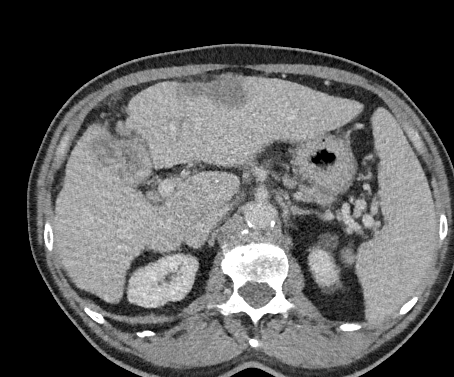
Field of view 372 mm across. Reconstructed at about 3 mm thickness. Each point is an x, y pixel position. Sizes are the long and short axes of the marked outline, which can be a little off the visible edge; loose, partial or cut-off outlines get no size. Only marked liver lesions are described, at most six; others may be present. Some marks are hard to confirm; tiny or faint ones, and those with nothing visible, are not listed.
CT of the upper abdomen with intravenous contrast, portal venous phase, axial image, soft-tissue window, W 400 L 40.
- Findings: One marked liver lesion appears as two separate parts on this slice. (1a) Lobulated hypoattenuating part in the right liver lobe, 56 by 37 mm overall, at (129, 158). (1b) 57 by 27 mm hypoattenuating, poorly enhancing part mainly in the left lobe, subcapsular, at (228, 91).
- Appearance: Part 1a's attenuation is about 65 HU; the adjacent liver is about 100 HU. It could be a cluster of lesions or two adjacent lesions that have merged.